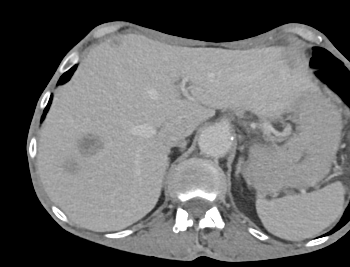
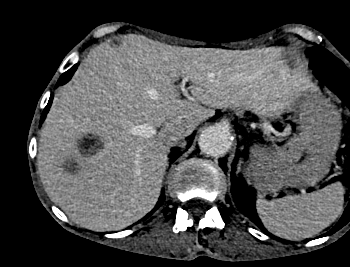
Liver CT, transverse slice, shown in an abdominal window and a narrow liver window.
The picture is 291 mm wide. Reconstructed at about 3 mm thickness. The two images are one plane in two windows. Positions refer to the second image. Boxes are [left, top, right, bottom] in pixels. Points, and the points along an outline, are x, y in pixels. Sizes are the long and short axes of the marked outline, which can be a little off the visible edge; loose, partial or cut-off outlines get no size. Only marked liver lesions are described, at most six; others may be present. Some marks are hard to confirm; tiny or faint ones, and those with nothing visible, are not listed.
{"findings": "This slice shows four marked areas, which belong to three liver lesions. (1a) Round hypoattenuating part, 23 by 19 mm, in the right liver lobe, within [77, 133, 103, 155]. (1b) 14 by 12 mm round hypoattenuating part in the right lobe, within [63, 158, 78, 173]. (2) Hypoattenuating lesion in the left liver lobe, at (290, 57). (3) Hypoattenuating lesion, 9 mm, in the liver, within [111, 37, 120, 46].", "appearance": "Part 1a is hypoattenuating to the liver parenchyma by about 40 HU (55 versus 95 HU).", "impression": "Multiple liver lesions in both lobes. All are hypoattenuating to the liver."}